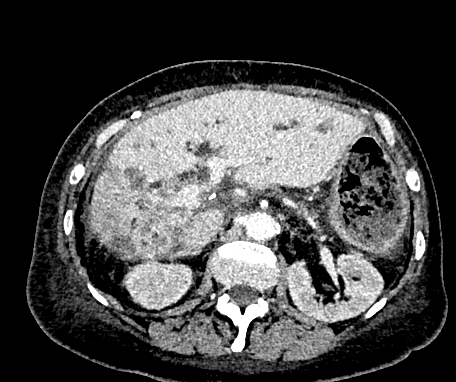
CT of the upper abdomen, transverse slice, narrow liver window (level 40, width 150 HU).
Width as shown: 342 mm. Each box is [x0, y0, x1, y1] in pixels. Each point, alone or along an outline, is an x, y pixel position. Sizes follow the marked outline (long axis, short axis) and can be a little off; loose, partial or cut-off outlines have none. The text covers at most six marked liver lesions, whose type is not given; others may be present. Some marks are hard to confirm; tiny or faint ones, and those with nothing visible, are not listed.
On this image: This slice shows three marked areas, which belong to two liver lesions. (1a) Heterogeneous part, in the right hepatic lobe, at (163, 235). It is larger on the slices above. (1b) Ovoid hypoattenuating part, in the right liver lobe, at (136, 179). It is larger on the slices above. (2) Oval hypoattenuating lesion, 13 x 9 mm, in the left lobe, outline 324,120 330,120 331,128 325,132 320,132 316,129 316,127. Part 1a could be a cluster of lesions or two adjacent lesions that have merged.
IMPRESSION: Multiple liver lesions in both lobes.